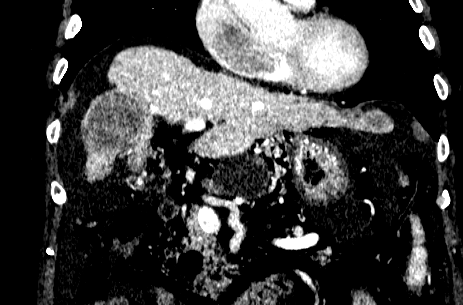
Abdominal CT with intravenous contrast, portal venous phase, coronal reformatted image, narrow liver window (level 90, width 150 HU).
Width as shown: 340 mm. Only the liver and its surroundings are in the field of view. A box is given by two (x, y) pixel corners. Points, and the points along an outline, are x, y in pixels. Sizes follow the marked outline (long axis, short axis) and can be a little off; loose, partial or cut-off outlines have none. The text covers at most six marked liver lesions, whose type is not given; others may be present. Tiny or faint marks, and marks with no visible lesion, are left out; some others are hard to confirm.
- Findings: This plane shows a rounded hypoattenuating lesion in the right hepatic lobe, about 50 by 42 mm.
- Appearance: Its attenuation is about 80 HU; the adjacent liver is about 120 HU.
- Position: It lies within (82, 91)-(145, 153).
- Impression: Rounded hypoattenuating lesion in the right hepatic lobe, 5.0 cm on this plane.